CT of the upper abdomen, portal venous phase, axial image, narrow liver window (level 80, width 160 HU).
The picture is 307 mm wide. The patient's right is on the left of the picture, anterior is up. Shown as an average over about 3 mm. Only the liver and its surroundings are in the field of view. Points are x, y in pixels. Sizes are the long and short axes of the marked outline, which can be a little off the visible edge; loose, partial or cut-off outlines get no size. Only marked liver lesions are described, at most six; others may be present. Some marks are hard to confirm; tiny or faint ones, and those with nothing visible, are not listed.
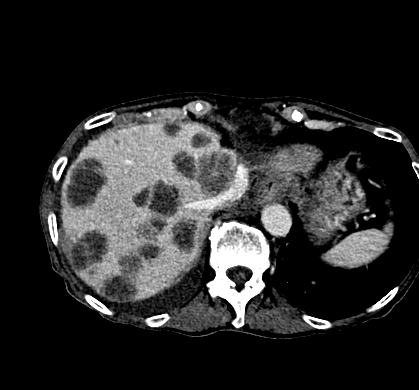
There are seven marked areas on this slice; they are parts of three liver lesions. (1a) Hypoattenuating part, 96 by 32 mm overall, in the right lobe, at (163, 201). (2a) Hypoattenuating, poorly enhancing part, 47 by 35 mm, in the liver, at (213, 172). (1b) 39 by 27 mm poorly enhancing, hypoattenuating part in the right lobe, at (87, 178). (1c) Round hypoattenuating part, 34 by 30 mm, in the right hepatic lobe, toward the back, at (87, 252). (1d) Poorly enhancing, hypoattenuating part, 24 by 19 mm, in the right hepatic lobe, at (184, 232). (2b) Round hypoattenuating, poorly enhancing part, 16 by 14 mm, in the liver, at (201, 141). Part 1a is hypoattenuating to the liver parenchyma by about 55 HU (45 versus 100 HU). It is partially enhancing, ranging from about 25 to 80 HU. It may consist of adjoining lesions.